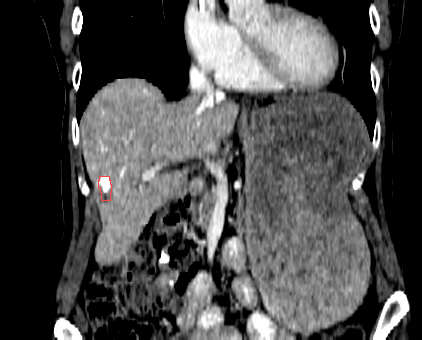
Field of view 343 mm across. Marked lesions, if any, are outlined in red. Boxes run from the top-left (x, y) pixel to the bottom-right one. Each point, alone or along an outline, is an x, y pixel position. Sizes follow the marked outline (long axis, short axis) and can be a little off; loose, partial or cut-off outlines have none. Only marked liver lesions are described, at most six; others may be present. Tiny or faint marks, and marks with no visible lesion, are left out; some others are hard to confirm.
CT of the liver with intravenous contrast, portal venous phase, coronal reconstruction, liver window.
On this image: There is a markedly hyperattenuating focal lesion in the right liver lobe, measuring about 20 x 9 mm. A markedly hyperattenuating focus of over 500 HU lies within it at (105, 180).
Summary: Markedly hyperattenuating focal lesion in the right liver lobe, 2.0 cm on this plane.